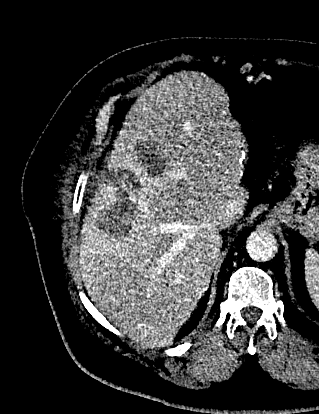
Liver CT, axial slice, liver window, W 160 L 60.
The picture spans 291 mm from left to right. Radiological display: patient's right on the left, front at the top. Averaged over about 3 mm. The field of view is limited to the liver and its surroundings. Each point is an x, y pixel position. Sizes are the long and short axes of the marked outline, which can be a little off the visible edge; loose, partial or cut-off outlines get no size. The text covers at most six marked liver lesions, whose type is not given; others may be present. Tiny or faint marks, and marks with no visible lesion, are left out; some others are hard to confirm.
One marked liver lesion appears as two separate parts on this slice. (1a) Large hypoattenuating part in the right hepatic lobe, at (117, 219). (1b) 36 by 22 mm ovoid hypoattenuating part mostly in the right hepatic lobe, at (154, 164). Part 1a measures about 45 HU against about 85 HU in the liver around it. It could be a cluster of lesions or two adjacent lesions that have merged.